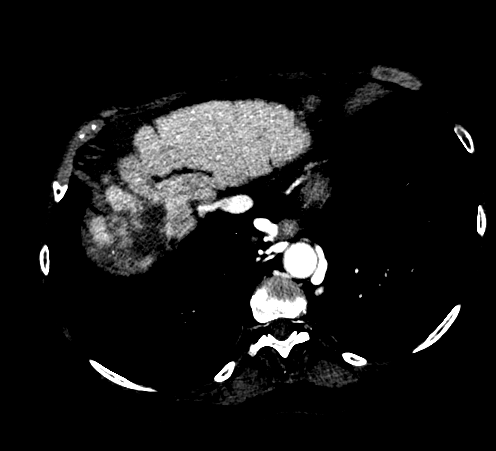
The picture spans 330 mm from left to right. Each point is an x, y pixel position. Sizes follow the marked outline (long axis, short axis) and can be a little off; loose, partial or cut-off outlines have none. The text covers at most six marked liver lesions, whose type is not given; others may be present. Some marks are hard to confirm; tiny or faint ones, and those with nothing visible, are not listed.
CT of the liver with intravenous contrast, portal venous phase, transverse slice, narrow liver window (level 120, width 180 HU).
- Findings: This slice shows a hypoattenuating lesion in the right hepatic lobe.
- Appearance: It measures about 75 HU against about 155 HU in the liver around it. It is partially enhancing, ranging from about 35 to 135 HU.
- Position: It lies at (131, 239).
- Impression: Hypoattenuating lesion in the right hepatic lobe.